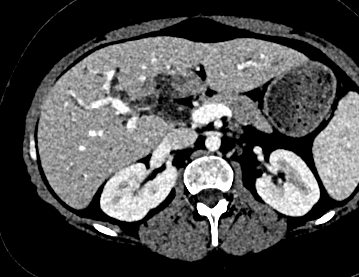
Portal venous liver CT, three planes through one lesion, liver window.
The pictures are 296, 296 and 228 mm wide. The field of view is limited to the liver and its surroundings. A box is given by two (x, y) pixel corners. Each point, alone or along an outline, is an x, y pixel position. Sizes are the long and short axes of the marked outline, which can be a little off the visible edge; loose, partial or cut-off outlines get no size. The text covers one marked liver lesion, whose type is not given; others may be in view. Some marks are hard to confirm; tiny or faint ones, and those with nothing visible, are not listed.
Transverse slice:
There is a hypoattenuating mass in the liver, abutting the liver capsule. It measures about 55 HU against about 90 HU in the liver around it. It enhances only in part, measuring from about 15 to 85 HU. Position: (164, 86).
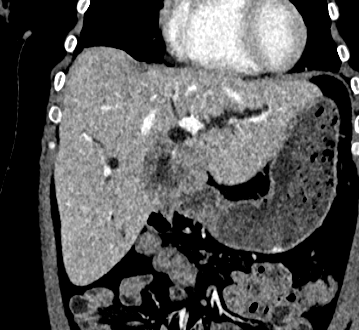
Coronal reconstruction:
Position: (168, 166).
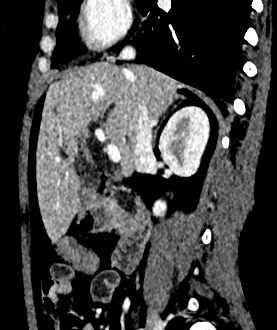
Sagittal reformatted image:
It lies at (86, 167).
IMPRESSION: Hypoattenuating mass in the liver.